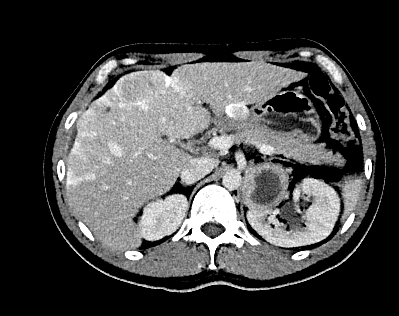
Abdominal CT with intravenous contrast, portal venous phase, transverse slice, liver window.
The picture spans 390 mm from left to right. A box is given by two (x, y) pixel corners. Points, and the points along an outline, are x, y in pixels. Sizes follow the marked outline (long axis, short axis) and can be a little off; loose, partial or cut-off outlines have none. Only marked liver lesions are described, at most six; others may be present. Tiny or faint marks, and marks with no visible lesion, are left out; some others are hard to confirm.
- Findings: At least two marked liver lesions are seen on this slice. (1) Mass in the liver, at (131, 88). (2) Rounded hyperattenuating focal lesion, 2.0 x 1.7 cm, in the left lobe, outline (235, 102) (243, 102) (247, 105) (248, 114) (244, 118) (239, 118) (230, 113) (229, 108) (231, 104).
- Impression: Multiple liver lesions.